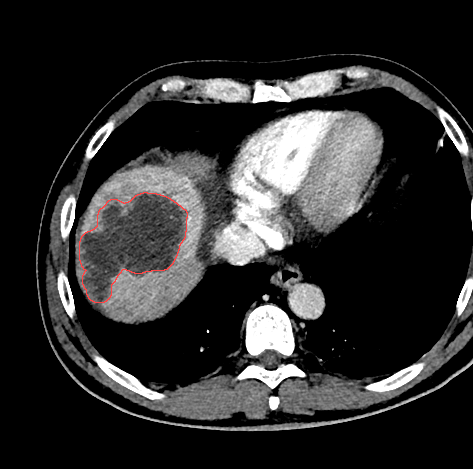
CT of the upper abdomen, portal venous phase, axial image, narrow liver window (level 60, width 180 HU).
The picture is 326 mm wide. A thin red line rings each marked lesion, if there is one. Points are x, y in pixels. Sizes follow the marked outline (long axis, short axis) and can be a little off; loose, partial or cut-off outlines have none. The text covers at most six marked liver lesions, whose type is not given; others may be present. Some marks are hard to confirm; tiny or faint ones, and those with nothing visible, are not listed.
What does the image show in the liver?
This slice shows a lobulated hypoattenuating focal lesion in the right lobe, about 89 x 61 mm overall.
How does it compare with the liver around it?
It measures about 20 HU against about 80 HU in the liver around it. It could be a cluster of lesions or two adjacent lesions that have merged.